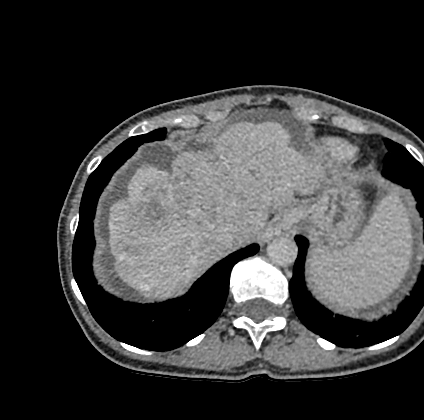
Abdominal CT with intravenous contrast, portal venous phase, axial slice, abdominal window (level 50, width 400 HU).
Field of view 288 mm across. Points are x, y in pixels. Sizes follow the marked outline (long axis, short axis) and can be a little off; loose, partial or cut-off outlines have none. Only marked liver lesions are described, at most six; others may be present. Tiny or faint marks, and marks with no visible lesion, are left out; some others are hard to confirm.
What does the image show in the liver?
This slice shows a heterogeneously enhancing lesion mainly in the right lobe.
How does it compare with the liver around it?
Its values run from about 45 to 115 HU.
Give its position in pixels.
Location on the image: (165, 200).